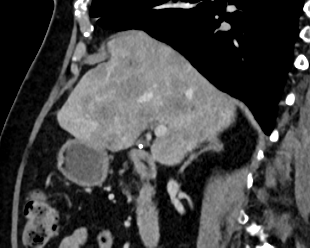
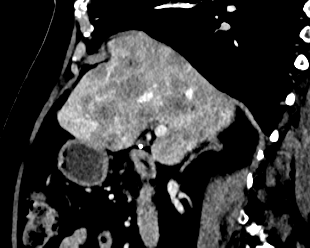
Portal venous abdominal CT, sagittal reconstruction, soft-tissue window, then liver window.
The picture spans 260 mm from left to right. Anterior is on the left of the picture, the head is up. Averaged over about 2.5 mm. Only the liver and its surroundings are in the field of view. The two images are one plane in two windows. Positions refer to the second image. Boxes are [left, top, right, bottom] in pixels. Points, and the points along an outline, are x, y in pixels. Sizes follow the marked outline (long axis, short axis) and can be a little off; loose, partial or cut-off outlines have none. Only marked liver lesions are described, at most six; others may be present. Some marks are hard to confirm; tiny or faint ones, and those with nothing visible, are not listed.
{"findings": "Large mildly hypoattenuating mass in the liver.", "appearance": "It is hypoattenuating to the liver parenchyma by about 10 HU (80 versus 90 HU). It may consist of adjoining lesions.", "position": "(120, 85).", "impression": "Large mildly hypoattenuating mass in the liver."}